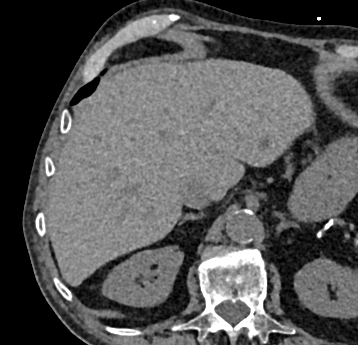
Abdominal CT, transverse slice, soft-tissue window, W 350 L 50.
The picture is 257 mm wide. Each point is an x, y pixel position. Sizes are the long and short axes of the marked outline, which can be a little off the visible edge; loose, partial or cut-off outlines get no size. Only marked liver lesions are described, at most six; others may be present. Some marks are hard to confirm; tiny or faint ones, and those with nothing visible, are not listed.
This slice shows a hypoattenuating lesion in the left liver lobe. It is larger on the slices above. It lies at (265, 142).